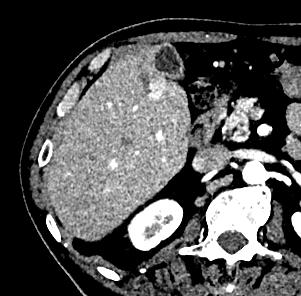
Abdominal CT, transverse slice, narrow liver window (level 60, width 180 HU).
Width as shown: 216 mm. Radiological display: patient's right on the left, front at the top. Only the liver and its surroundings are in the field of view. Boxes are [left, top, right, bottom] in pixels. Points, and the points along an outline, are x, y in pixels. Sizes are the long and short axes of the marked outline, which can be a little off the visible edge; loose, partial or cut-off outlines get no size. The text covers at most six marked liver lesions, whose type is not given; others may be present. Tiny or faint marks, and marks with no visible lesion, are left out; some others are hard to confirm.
- Findings: One marked liver lesion appears as two separate parts on this slice. (1a) Hyperattenuating part, 16 x 11 mm, in the liver, within [150, 78, 164, 99]. (1b) Hypoattenuating part, in the liver, at (145, 77).
- Appearance: Part 1a is hyperattenuating to the liver parenchyma by about 35 HU (120 versus 85 HU).